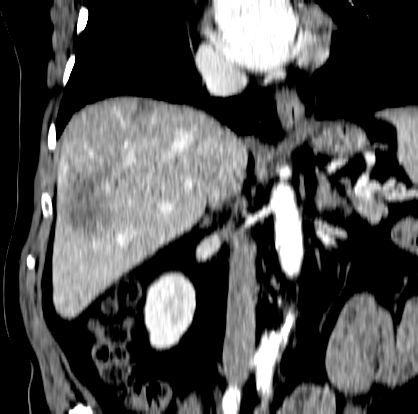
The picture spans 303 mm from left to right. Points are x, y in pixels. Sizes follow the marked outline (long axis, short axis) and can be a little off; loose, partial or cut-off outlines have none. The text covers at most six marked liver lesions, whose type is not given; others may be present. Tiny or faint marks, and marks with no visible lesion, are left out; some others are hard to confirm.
CT of the upper abdomen, coronal reformatted image, narrow liver window (level 60, width 180 HU).
On this image: This plane shows two marked liver lesions. (1) 5.0 x 3.8 cm hypoattenuating lesion in the right hepatic lobe, at (87, 210). (2) 1.9 x 1.3 cm hypoattenuating focal lesion in the right hepatic lobe, abutting the liver capsule, at (143, 109). Lesion 1's attenuation is about 65 HU; the adjacent liver is about 95 HU.
Summary: Multiple liver lesions in the right lobe, up to 5.0 cm here.